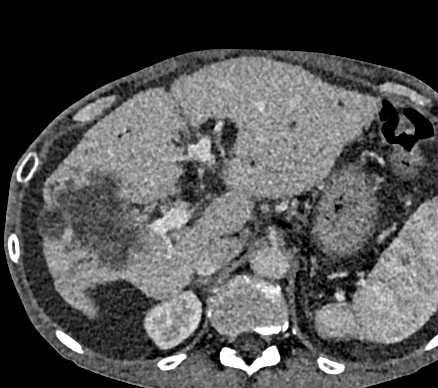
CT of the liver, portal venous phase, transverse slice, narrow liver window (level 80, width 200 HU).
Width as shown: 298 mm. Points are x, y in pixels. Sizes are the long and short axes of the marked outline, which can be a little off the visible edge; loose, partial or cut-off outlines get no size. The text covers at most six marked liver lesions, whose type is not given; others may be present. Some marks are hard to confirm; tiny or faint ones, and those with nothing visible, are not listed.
On this image: This slice shows a hypoattenuating mass in the right lobe, about 78 x 62 mm. Its attenuation is about 50 HU; the adjacent liver is about 95 HU. It enhances only in part, measuring from about 25 to 85 HU.
Impression: Hypoattenuating mass in the right lobe, up to 7.8 cm here.